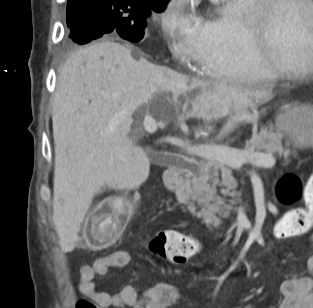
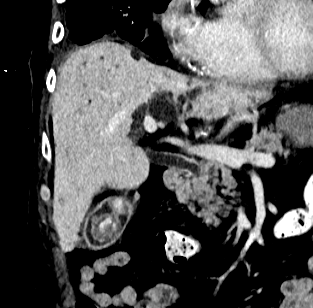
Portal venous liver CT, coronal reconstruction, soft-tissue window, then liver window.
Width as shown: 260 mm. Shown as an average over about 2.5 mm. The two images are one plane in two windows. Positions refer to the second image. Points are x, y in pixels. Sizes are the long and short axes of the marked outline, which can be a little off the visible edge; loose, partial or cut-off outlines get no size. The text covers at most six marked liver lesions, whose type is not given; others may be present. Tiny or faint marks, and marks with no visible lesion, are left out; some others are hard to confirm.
Description: Three marked liver lesions are seen on this plane. (1) Hypoattenuating lesion in the liver, at (165, 106). (2) Hypoattenuating lesion, 10 by 8 mm, in the liver, subcapsular, at (136, 54). (3) Hypoattenuating focal lesion, 3 mm, in the right hepatic lobe, at (101, 58). Lesion 3 is too small to characterize. Lesion 1's attenuation is about 20 HU; the adjacent liver is about 100 HU. It is partially enhancing, ranging from about 5 to 70 HU.
Summary: Multiple liver lesions. All are hypoattenuating to the liver.